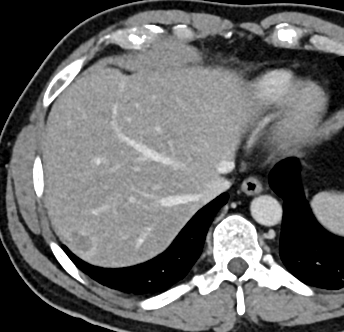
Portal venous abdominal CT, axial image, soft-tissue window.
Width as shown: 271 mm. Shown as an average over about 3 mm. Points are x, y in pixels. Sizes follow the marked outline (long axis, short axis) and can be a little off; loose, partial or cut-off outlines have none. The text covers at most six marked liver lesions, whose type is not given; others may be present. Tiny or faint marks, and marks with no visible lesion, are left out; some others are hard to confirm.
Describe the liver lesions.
Ovoid hypoattenuating lesion in the right lobe, toward the back, about 1.9 x 1.4 cm.
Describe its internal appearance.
It measures about 65 HU against about 90 HU in the liver around it.